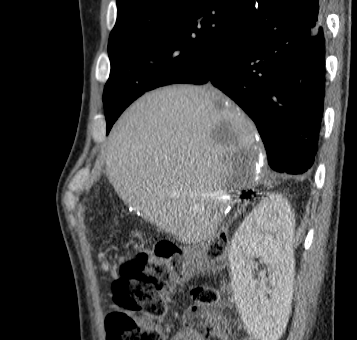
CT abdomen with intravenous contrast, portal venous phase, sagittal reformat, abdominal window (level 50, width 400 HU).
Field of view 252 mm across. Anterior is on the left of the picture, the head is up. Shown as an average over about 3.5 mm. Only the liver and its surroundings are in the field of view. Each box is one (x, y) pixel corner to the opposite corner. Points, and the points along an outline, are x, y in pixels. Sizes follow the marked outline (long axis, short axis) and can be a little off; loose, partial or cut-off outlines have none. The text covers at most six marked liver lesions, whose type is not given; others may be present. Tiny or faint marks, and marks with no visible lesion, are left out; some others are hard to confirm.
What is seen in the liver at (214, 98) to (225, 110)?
Round hypoattenuating lesion in the liver, about 10 by 9 mm. It measures about 35 HU against about 85 HU in the liver around it.
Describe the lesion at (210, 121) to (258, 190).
Lobulated hypoattenuating, poorly enhancing mass lesion in the liver, about 50 by 26 mm overall. It is hypoattenuating to the liver parenchyma by about 45 HU (45 versus 90 HU). Its outline is notched, as when neighboring lesions touch.